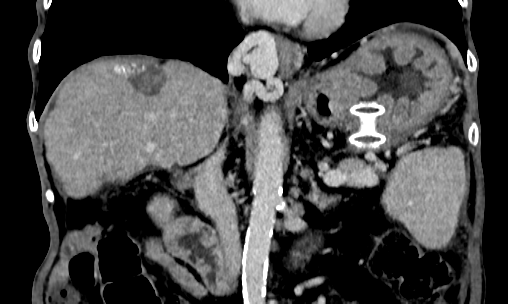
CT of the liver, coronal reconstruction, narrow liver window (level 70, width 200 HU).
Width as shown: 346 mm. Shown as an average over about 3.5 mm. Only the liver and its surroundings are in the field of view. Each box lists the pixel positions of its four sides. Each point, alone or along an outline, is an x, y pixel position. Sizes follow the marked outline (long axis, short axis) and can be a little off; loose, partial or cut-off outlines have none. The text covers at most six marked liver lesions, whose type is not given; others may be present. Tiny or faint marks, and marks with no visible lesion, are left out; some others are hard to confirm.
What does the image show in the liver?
Hypoattenuating lesion in the right hepatic lobe.
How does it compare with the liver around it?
It measures about 45 HU against about 80 HU in the liver around it.
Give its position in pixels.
Location on the image: (148, 80).